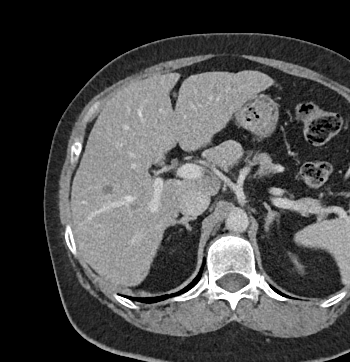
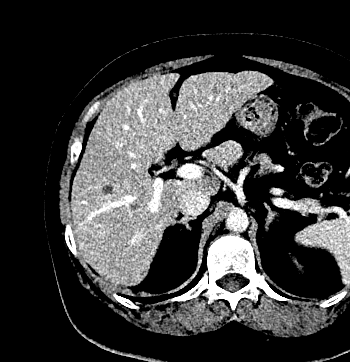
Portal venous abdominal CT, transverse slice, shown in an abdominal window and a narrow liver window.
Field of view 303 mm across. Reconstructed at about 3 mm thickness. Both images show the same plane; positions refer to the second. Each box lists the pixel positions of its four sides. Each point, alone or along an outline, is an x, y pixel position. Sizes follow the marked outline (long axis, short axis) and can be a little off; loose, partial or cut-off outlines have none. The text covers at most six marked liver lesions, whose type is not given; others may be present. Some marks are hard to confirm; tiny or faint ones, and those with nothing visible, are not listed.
FINDINGS: A hypoattenuating lesion is seen in the right lobe; it measures about 9 by 7 mm on this slice. At this size it is too small to characterize. Location on the image: left=103, top=185, right=112, bottom=193.
Impression: Hypoattenuating lesion, 9 mm, in the right lobe.